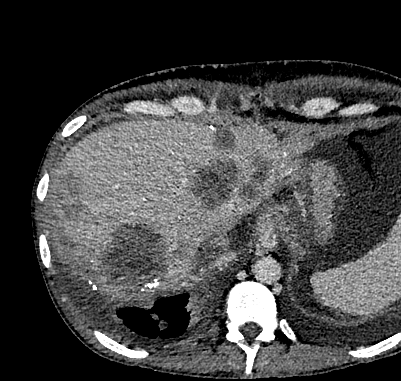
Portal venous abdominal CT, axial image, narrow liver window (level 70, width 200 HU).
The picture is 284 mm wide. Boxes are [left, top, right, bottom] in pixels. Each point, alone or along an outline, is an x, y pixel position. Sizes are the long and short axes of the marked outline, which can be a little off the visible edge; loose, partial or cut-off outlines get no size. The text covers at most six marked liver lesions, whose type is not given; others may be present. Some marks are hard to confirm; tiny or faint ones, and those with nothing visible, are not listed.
There are four marked areas on this slice; they are parts of three liver lesions. (1a) Large hypoattenuating, poorly enhancing part, mainly in the right lobe, at (137, 255). (1b) Lobulated poorly enhancing, hypoattenuating part, 60 x 34 mm overall, mainly in the left lobe, outline 254,152 259,153 270,162 269,175 266,180 259,186 258,197 252,202 246,202 234,194 227,202 214,210 202,209 191,192 193,176 197,169 215,159 227,157 231,159 246,176 249,172 249,157. (2) Lobulated faintly hypoattenuating mass, in the right liver lobe, at (72, 206). (3) Round hypoattenuating, poorly enhancing lesion, 16 x 14 mm, in the left lobe, outline 223,129 229,130 232,133 234,139 233,146 226,150 220,149 215,144 216,134. Part 1a's attenuation is about 40 HU; the adjacent liver is about 75 HU. It may consist of adjoining lesions.